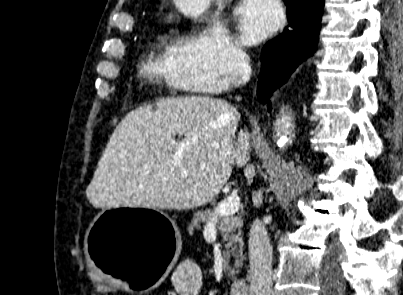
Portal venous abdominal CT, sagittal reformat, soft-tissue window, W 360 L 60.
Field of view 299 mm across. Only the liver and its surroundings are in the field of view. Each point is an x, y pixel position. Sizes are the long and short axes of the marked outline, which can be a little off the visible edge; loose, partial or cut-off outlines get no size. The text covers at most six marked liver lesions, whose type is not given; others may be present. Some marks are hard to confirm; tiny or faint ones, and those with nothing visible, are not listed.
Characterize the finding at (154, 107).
Hypoattenuating focal lesion in the liver, about 6 x 4 mm.
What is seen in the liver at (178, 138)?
Hypoattenuating lesion in the liver, about 6 x 4 mm. It is too small to characterize.